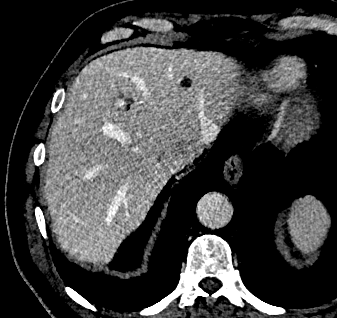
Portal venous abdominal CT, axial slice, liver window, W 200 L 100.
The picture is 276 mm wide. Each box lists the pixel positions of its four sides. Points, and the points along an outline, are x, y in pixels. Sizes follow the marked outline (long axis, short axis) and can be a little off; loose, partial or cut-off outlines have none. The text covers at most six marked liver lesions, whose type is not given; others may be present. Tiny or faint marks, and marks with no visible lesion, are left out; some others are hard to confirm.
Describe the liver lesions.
This slice shows a hypoattenuating lesion in the left lobe, about 0.9 cm. At this size it is too small to characterize.
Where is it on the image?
Location on the image: left=181, top=77, right=191, bottom=87.